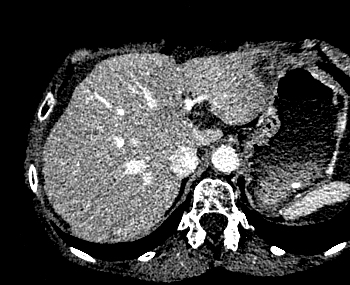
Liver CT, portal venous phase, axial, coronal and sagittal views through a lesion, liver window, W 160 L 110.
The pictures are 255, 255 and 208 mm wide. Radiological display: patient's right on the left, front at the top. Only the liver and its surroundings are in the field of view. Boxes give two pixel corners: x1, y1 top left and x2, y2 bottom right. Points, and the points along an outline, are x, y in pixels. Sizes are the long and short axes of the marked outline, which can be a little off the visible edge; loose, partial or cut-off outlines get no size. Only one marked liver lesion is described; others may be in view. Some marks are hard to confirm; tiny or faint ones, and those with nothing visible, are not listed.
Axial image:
There is a round hypoattenuating lesion in the left hepatic lobe, measuring about 2.4 x 2.1 cm. Its attenuation is about 70 HU; the adjacent liver is about 105 HU. It lies within x1=252 y1=54 x2=280 y2=84.
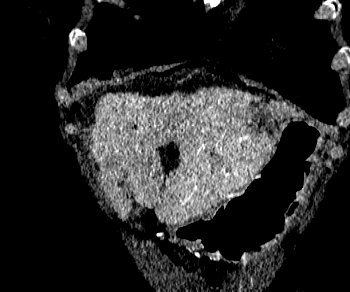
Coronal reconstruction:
3.0 x 2.2 cm. Location on the image: x1=250 y1=99 x2=280 y2=135.
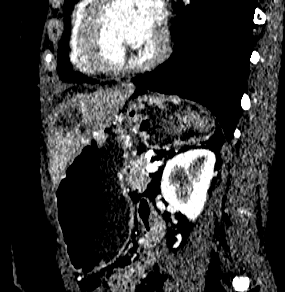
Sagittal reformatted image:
2.8 x 2.1 cm. Location on the image: x1=54 y1=99 x2=86 y2=133.
Impression: The lesion is 2.3 x 2.4 x 2.7 cm in extent (transverse x anteroposterior x craniocaudal), about 5.7 mL.